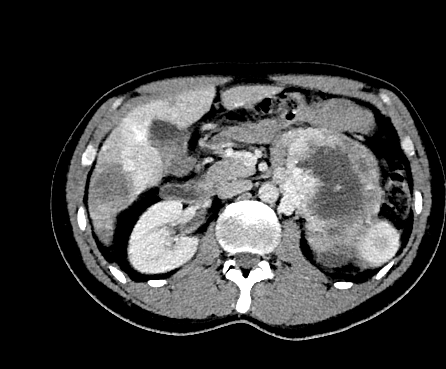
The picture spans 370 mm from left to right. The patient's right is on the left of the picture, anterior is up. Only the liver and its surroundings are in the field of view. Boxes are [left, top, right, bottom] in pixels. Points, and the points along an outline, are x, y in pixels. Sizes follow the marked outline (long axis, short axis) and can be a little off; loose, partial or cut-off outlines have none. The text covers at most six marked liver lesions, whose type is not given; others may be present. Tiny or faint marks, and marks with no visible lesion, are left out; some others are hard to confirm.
Portal venous CT of the liver, axial image, liver window.
Findings: A rounded hypoattenuating, poorly enhancing lesion is seen in the right liver lobe, abutting the liver capsule; it measures about 4.1 x 3.5 cm on this slice. It is hypoattenuating to the liver parenchyma by about 35 HU (50 versus 85 HU). Location on the image: [90, 162, 131, 206].
IMPRESSION: Rounded hypoattenuating, poorly enhancing lesion in the right liver lobe, up to 4.1 cm here.